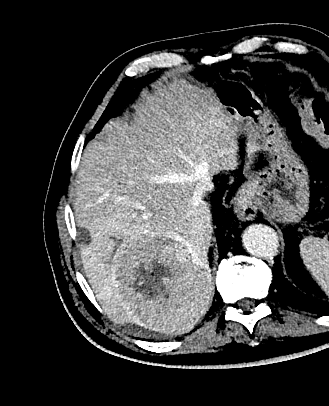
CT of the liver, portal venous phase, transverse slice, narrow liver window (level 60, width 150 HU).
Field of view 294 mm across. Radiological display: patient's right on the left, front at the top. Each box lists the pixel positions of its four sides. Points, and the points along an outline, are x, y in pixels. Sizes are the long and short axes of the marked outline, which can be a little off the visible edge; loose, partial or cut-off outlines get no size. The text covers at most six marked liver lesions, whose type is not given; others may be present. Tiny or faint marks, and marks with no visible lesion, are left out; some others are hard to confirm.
Findings: Two marked liver lesions are seen on this slice. (1) Oval slightly hypoattenuating lesion, 9.4 x 7.2 cm, in the right hepatic lobe, within left=116, top=236, right=212, bottom=331. (2) Hypoattenuating, poorly enhancing lesion, 1.6 x 1.4 cm, in the right liver lobe, within left=76, top=228, right=91, bottom=244. Lesion 1 is hypoattenuating to the liver parenchyma by about 10 HU (80 versus 90 HU).
Summary: Multiple liver lesions in the right lobe, up to 9.4 cm here.